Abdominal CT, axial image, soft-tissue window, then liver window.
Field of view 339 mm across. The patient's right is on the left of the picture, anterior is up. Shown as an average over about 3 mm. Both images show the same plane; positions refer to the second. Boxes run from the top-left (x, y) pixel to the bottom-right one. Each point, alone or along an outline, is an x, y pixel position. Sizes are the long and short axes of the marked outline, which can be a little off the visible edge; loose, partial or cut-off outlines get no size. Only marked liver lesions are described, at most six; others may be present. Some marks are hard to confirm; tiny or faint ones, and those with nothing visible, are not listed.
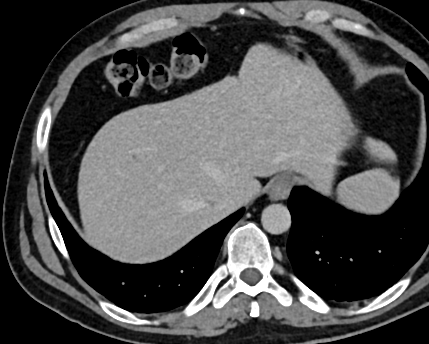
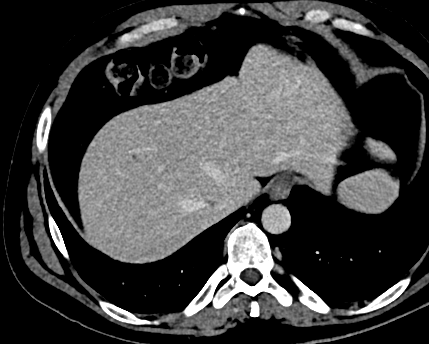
Description: Hypoattenuating lesion in the right hepatic lobe, about 3 mm. It is too small to characterize. Location on the image: (133, 155) to (135, 158).
Impression: Hypoattenuating lesion in the right hepatic lobe, 3 mm on this slice.